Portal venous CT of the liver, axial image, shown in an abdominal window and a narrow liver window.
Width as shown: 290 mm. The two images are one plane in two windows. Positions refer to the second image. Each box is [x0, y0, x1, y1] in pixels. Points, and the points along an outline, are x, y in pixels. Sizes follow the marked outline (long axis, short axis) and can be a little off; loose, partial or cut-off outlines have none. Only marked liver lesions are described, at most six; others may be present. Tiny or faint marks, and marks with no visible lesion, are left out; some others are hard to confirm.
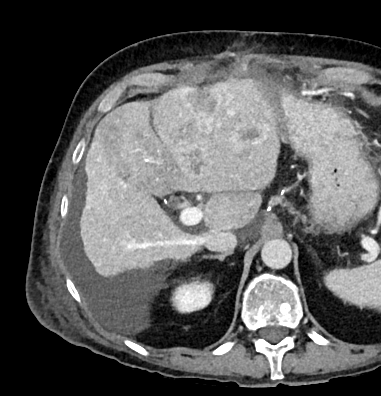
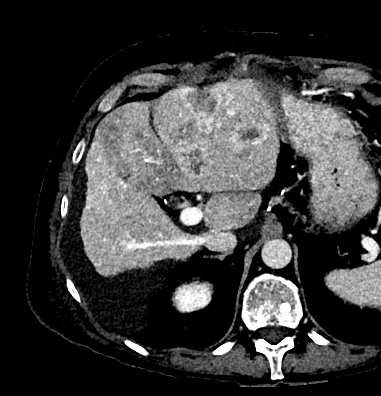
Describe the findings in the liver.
At least four marked liver lesions are seen on this slice. (1) Hypoattenuating lesion, mostly in the right hepatic lobe, at (154, 180). This slice passes near its lower end. (2) Ovoid hypoattenuating focal lesion, 24 by 19 mm, mainly in the left lobe, within [186, 87, 216, 112]. (3) 16 by 13 mm hypoattenuating lesion in the left hepatic lobe, within [239, 125, 259, 141]. (4) 17 by 10 mm hypoattenuating focal lesion in the liver, within [189, 151, 203, 172].
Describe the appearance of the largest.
Lesion 1 measures about 95 HU against about 115 HU in the liver around it.